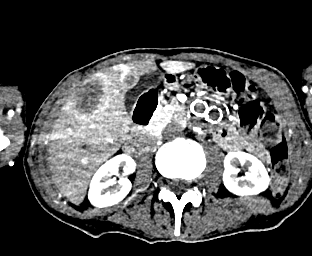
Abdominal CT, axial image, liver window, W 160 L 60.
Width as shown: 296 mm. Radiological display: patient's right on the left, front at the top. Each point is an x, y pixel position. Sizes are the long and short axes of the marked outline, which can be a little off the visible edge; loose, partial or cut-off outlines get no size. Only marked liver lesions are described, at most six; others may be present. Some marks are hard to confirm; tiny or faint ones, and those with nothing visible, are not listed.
{"findings": "Two focal liver lesions are marked on this slice. (1) 36 x 28 mm hypoattenuating mass in the right lobe, at (87, 96). (2) 13 x 12 mm rounded hypoattenuating focal lesion in the liver, at (130, 80).", "appearance": "Lesion 1's attenuation is about 55 HU; the adjacent liver is about 100 HU.", "impression": "Multiple liver lesions, up to 3.6 cm here."}